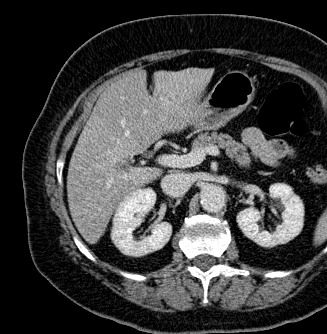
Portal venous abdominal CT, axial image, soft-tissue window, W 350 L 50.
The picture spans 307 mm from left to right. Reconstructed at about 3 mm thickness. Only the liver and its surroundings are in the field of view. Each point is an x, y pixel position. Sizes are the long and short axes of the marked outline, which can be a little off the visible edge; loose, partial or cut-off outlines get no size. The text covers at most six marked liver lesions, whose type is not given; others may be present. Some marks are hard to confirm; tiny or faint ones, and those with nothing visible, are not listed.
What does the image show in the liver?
A hypoattenuating lesion is seen in the right liver lobe.
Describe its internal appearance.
It measures about 35 HU against about 95 HU in the liver around it.
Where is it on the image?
Location on the image: (119, 166).